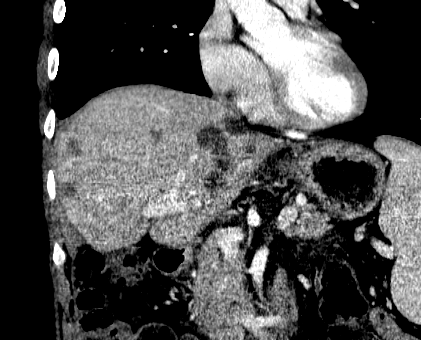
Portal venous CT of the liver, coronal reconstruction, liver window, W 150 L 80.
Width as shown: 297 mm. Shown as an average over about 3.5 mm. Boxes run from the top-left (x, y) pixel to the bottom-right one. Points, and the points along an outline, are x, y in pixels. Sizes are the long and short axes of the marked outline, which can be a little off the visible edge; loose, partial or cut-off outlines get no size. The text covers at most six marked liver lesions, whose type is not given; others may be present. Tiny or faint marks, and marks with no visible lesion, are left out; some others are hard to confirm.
This plane shows five marked areas, which belong to four liver lesions. (1a) Poorly enhancing, hypoattenuating part, 47 x 21 mm overall, in the liver, outline 206,125 213,125 223,130 226,136 226,155 231,159 232,162 231,169 225,177 224,185 216,190 208,190 204,185 207,174 212,169 214,164 215,156 201,148 197,142 198,130. (1b) 15 x 11 mm ovoid hypoattenuating part in the liver, outline 228,116 236,116 239,119 242,125 241,132 231,132 227,129 226,119. (2) Hypoattenuating, poorly enhancing lesion, 12 x 10 mm, in the liver, outline 64,183 69,183 74,187 75,192 72,196 63,196 59,193 59,187. (3) Hypoattenuating lesion, 12 x 9 mm, in the liver, outline 71,139 76,140 79,145 80,152 77,155 73,155 68,152 67,145. (4) 8 mm hypoattenuating lesion in the liver, within (151, 130) to (160, 139). Part 1a is hypoattenuating to the liver parenchyma by about 50 HU (40 versus 90 HU). It could be a cluster of lesions or two adjacent lesions that have merged.